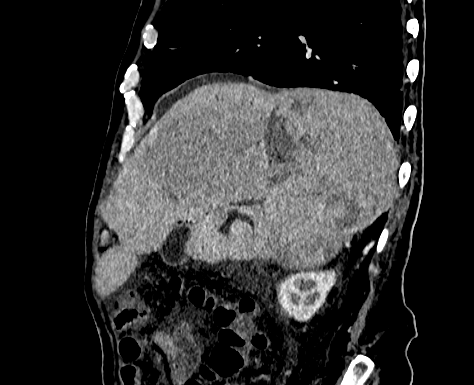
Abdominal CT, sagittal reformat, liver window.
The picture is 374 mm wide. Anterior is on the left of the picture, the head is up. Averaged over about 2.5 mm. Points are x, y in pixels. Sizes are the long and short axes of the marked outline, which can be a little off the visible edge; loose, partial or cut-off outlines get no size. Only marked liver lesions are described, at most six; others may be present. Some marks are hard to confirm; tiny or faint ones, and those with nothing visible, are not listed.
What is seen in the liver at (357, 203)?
Mildly hypoattenuating lesion in the right liver lobe, toward the back. Its attenuation is about 50 HU; the adjacent liver is about 60 HU.
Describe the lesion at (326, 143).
Large heterogeneous mass lesion in the right liver lobe, subcapsular.